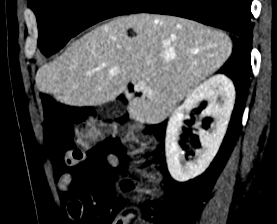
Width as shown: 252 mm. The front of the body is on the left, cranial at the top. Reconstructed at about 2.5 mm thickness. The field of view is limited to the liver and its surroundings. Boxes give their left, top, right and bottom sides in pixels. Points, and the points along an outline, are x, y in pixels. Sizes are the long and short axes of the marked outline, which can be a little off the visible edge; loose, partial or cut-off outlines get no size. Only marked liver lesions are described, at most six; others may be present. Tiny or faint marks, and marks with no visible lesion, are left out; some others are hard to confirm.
CT of the liver with intravenous contrast, portal venous phase, sagittal reconstruction, narrow liver window (level 100, width 200 HU).
- Findings: This plane shows a hypoattenuating lesion in the right hepatic lobe, about 10 by 8 mm.
- Appearance: It is hypoattenuating to the liver parenchyma by about 90 HU (30 versus 120 HU). Its margin is well defined.
- Position: Its edge follows (129, 27) (131, 27) (133, 29) (135, 32) (135, 35) (129, 36) (127, 34) (127, 30).
- Impression: Hypoattenuating lesion, 1.0 cm, in the right hepatic lobe.